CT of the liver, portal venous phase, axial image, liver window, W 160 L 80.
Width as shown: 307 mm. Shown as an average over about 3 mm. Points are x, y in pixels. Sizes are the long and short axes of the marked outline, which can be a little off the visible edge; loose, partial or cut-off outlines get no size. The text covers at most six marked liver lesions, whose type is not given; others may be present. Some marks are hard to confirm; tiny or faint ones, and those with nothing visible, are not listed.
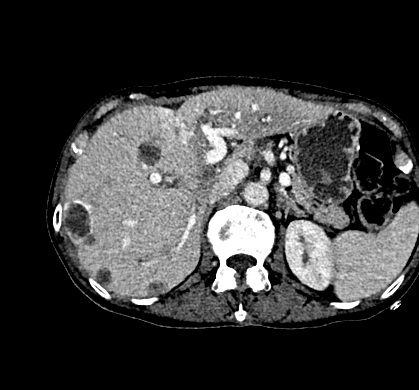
- Findings: This slice shows at least four marked areas, which belong to at least three liver lesions. (1a) Lobulated hypoattenuating part in the right hepatic lobe, at (80, 224). This slice passes near its lower end. (2) Rounded hypoattenuating, poorly enhancing focal lesion, 19 x 17 mm, in the right lobe, at (149, 153). (3) 13 x 12 mm rounded hypoattenuating lesion in the right lobe, toward the back, at (103, 277). (1b) Hypoattenuating, poorly enhancing part, in the right liver lobe, posteriorly, at (155, 288). It is larger on the slices above.
- Appearance: Part 1a's attenuation is about 40 HU; the adjacent liver is about 95 HU. It may consist of adjoining lesions. It is well circumscribed.
- Impression: Multiple liver lesions in the right lobe. All are hypoattenuating to the liver.